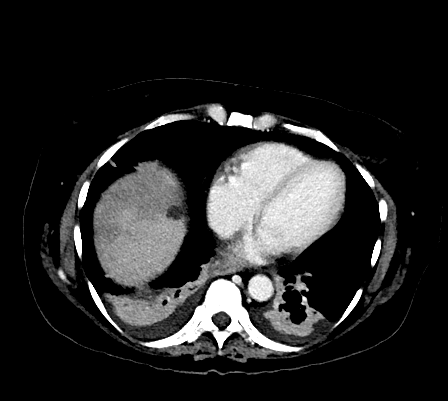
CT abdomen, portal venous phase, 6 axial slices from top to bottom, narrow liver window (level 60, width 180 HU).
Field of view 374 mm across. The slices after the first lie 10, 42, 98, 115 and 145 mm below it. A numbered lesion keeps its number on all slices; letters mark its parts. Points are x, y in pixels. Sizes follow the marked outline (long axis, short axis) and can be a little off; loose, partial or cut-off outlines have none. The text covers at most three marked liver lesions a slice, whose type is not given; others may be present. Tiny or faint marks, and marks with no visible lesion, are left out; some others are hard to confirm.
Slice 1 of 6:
(1) Hypoattenuating focal lesion in the liver, about 1.4 x 1.2 cm. It is hypoattenuating to the liver parenchyma by about 65 HU (5 versus 70 HU). Location on the image: (175, 212).
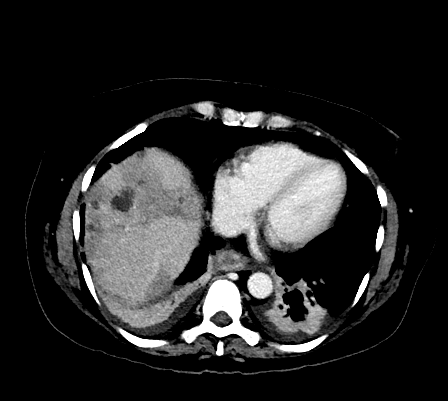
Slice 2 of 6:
There are at least four marked areas on this slice; they are parts of at least three liver lesions. (2a) Ovoid hypoattenuating part in the right liver lobe, at (123, 202). This slice passes near its upper end. (2b) Hypoattenuating part in the right hepatic lobe, at (94, 226). It is larger on the slices below. (3) Hypoattenuating lesion, 0.7 cm, in the right liver lobe, at (95, 204). At this size, lesion 3 is too small to characterize. Part 2a is hypoattenuating to the liver parenchyma by about 60 HU (10 versus 70 HU). It is well circumscribed.
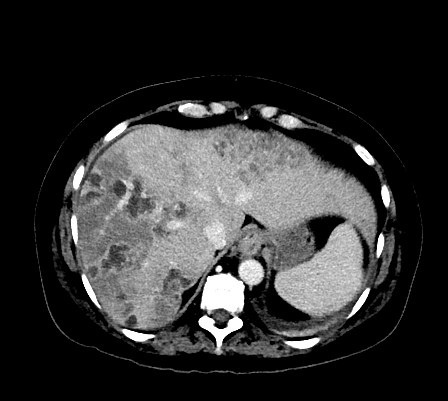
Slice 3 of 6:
This slice shows at least five marked liver lesions. (2) Large hypoattenuating mass lesion, mostly in the right hepatic lobe, at (132, 234). (4) Large faintly hypoattenuating mass, in the left liver lobe, at (270, 151). (5) Hypoattenuating mass lesion in the liver, subcapsular, at (175, 283). Lesion 2 measures about 50 HU against about 75 HU in the liver around it. It enhances only in part, measuring from about 15 to 75 HU.
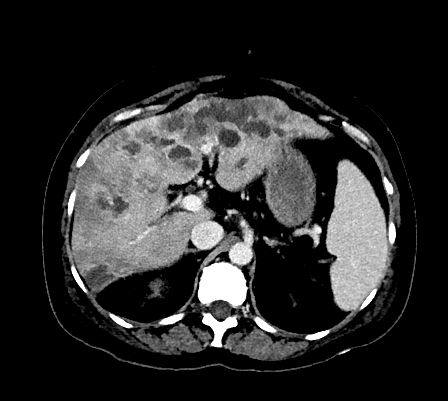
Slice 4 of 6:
At least five marked liver lesions are seen on this slice. (4) Large hypoattenuating mass lesion, mainly in the left lobe, abutting the liver capsule, at (176, 139). (2) Lobulated hypoattenuating lesion, in the right hepatic lobe, toward the back, subcapsular, at (101, 275). This slice passes near its lower end. (6) Lobulated hypoattenuating lesion in the right lobe, at (115, 201). Lesion 4 measures about 45 HU against about 80 HU in the liver around it. It is partially enhancing, ranging from about 20 to 85 HU.
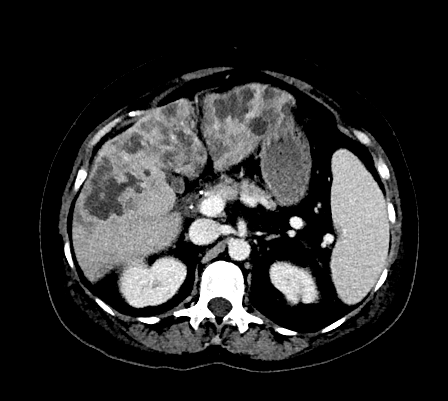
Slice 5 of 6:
This slice shows seven marked areas, which belong to four liver lesions. (4a) Large hypoattenuating part in the left hepatic lobe, subcapsular, at (268, 111). (4b) Lobulated hypoattenuating part, 5.9 x 5.0 cm overall, mainly in the left lobe, at (178, 146). (6) Hypoattenuating mass lesion in the right hepatic lobe, at (107, 194). Part 4a's attenuation is about 40 HU; the adjacent liver is about 90 HU. It is partially enhancing, ranging from about 15 to 80 HU.
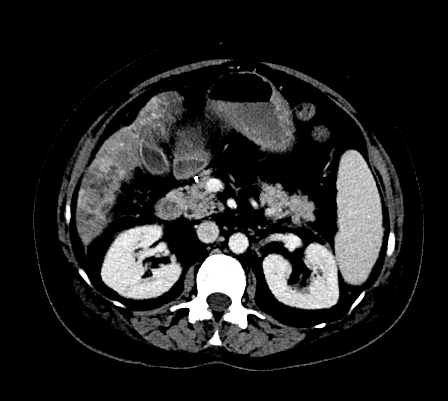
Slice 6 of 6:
At least two marked liver lesions are seen on this slice. (6) Poorly enhancing, hypoattenuating lesion in the right liver lobe, abutting the liver capsule, at (99, 189). (4) Round hypoattenuating lesion, in the left hepatic lobe, abutting the liver capsule, at (174, 107). It is larger on the slices above. Lesion 6 measures about 45 HU against about 100 HU in the liver around it. It could be a cluster of lesions or two adjacent lesions that have merged.
IMPRESSION: The scan holds more than 15 marked liver lesions in both lobes.